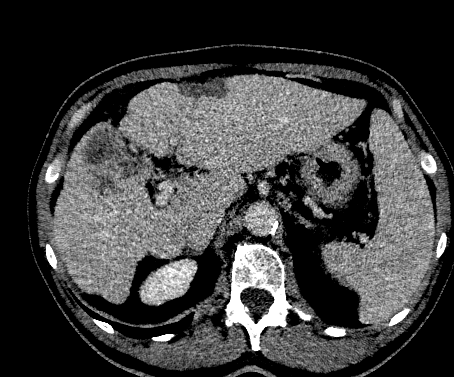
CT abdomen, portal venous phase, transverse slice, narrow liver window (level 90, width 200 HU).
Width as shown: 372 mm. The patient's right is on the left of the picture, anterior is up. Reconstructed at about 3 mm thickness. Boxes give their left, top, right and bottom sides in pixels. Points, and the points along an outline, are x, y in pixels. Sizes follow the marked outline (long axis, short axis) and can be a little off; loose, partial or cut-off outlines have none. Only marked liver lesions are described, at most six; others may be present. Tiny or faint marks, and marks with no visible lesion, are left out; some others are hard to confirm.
Findings: One marked liver lesion appears as two separate parts on this slice. (1a) Large hypoattenuating, poorly enhancing part in the right hepatic lobe, at (102, 148). (1b) Lobulated hypoattenuating, poorly enhancing part, 3.6 x 1.7 cm overall, mainly in the left lobe, abutting the liver capsule, within left=184, top=77, right=227, bottom=97. Part 1a is hypoattenuating to the liver parenchyma by about 35 HU (60 versus 95 HU). It may consist of adjoining lesions.